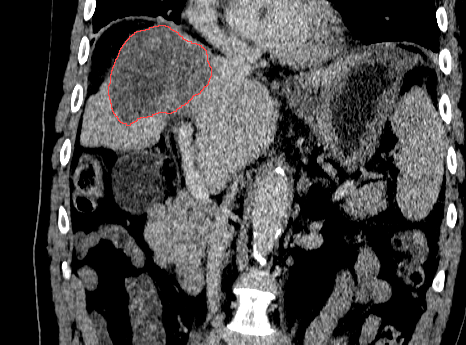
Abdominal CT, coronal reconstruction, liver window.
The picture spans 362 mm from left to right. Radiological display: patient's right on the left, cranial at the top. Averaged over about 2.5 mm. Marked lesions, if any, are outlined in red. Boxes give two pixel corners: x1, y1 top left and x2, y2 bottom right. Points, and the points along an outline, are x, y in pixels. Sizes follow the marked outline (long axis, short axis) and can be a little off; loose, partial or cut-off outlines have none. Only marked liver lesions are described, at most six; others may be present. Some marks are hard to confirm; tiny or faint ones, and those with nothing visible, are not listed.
There is a hypoattenuating lesion mainly in the right lobe, subcapsular, measuring about 86 x 67 mm. Its attenuation is about 40 HU; the adjacent liver is about 70 HU.